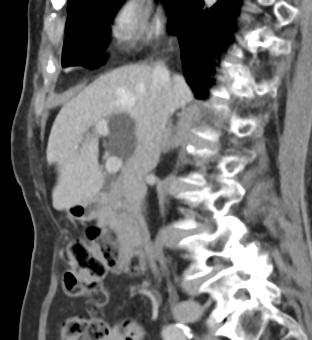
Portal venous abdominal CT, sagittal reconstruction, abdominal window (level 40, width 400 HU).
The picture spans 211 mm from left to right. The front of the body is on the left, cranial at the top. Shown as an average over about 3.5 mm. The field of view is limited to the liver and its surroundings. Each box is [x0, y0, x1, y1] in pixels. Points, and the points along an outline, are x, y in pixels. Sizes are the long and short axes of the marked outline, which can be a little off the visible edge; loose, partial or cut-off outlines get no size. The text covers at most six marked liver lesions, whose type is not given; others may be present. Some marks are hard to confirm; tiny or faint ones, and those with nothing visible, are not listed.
{"findings": "Ovoid hypoattenuating focal lesion in the liver, about 32 x 19 mm.", "appearance": "It measures about 15 HU against about 110 HU in the liver around it. It is well circumscribed.", "position": "[108, 112, 136, 156].", "impression": "Ovoid hypoattenuating focal lesion in the liver, up to 3.2 cm here."}